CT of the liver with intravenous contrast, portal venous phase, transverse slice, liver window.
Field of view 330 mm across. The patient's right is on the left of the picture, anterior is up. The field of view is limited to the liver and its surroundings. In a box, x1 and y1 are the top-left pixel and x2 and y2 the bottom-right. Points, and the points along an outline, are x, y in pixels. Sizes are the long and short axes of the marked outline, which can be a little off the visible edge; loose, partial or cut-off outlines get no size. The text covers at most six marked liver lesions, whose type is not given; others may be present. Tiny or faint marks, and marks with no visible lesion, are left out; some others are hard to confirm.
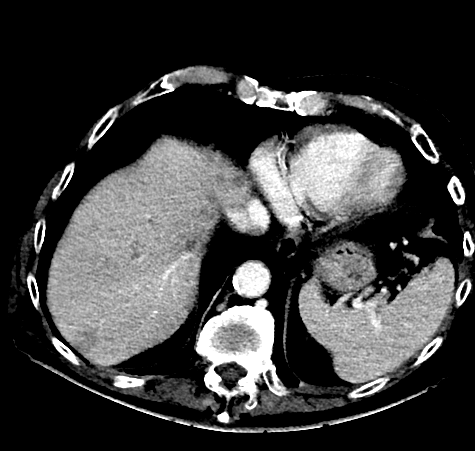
At least two marked liver lesions are seen on this slice. (1) Hypoattenuating lesion in the right hepatic lobe, posteriorly, at (88, 335). It is larger on the slices below. (2) Hypoattenuating focal lesion, 0.7 cm, in the liver, outline 189,240 195,241 195,244 192,248 188,248 186,245 187,241. Lesion 2 is too small to characterize. Lesion 1 is hypoattenuating to the liver parenchyma by about 20 HU (80 versus 100 HU).